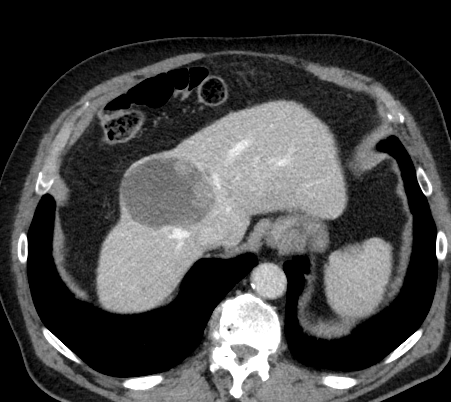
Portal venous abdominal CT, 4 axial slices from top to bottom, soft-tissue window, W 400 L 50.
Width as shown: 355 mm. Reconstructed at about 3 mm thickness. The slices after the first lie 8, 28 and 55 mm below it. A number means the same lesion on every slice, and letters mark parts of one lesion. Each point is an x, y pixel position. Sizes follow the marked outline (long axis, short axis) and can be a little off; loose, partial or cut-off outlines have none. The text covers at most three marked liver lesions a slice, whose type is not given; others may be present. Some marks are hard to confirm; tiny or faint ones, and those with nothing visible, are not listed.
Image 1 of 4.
(1) Oval hypoattenuating mass lesion in the liver, subcapsular, about 7.5 x 5.6 cm. Its attenuation is about 40 HU; the adjacent liver is about 130 HU. It enhances only in part, measuring from about 20 to 85 HU.
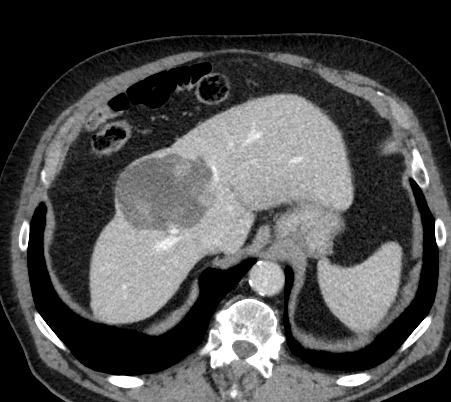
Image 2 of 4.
(1) An oval hypoattenuating lesion is seen in the liver, abutting the liver capsule; it measures about 7.9 x 6.0 cm on this slice. It measures about 45 HU against about 130 HU in the liver around it. It is partially enhancing, ranging from about 20 to 90 HU.
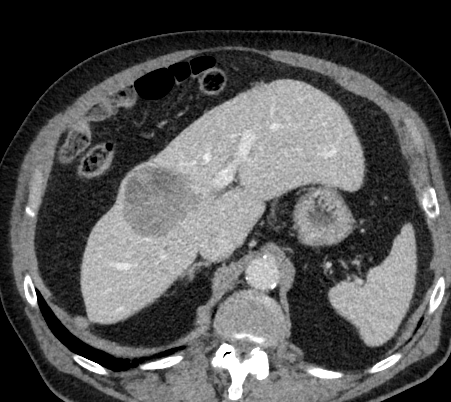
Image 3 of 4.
(1) Rounded hypoattenuating mass lesion in the liver, about 6.1 x 5.6 cm. It is hypoattenuating to the liver parenchyma by about 60 HU (70 versus 130 HU). It is well circumscribed.
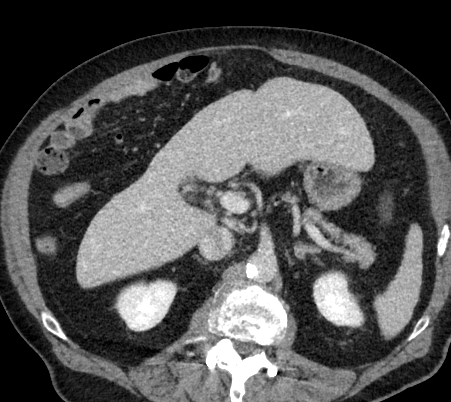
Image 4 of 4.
No focal liver lesion is marked on this slice. Liver attenuation is about 130 HU.
Summary: One liver lesion is marked in the scan in both lobes. It is 7.8 x 6.6 x 7.0 cm in extent (transverse x anteroposterior x craniocaudal), about 170 mL.